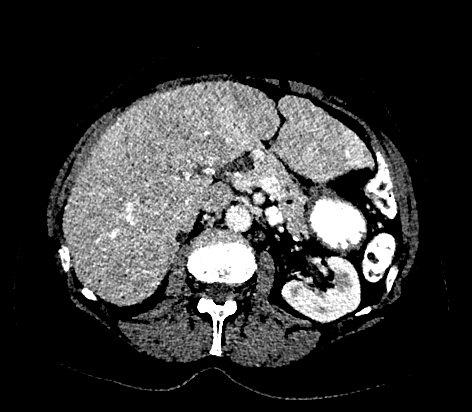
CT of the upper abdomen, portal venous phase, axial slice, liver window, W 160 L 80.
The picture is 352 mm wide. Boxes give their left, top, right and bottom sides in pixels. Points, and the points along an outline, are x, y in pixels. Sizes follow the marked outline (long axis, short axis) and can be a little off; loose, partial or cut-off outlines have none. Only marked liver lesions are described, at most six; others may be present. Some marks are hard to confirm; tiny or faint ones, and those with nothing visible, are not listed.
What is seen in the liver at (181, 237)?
Hypoattenuating focal lesion in the liver, subcapsular, about 8 mm.
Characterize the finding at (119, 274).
Slightly hypoattenuating lesion in the right lobe, posteriorly. It is hypoattenuating to the liver parenchyma by about 10 HU (85 versus 95 HU). Its outline is notched, as when neighboring lesions touch.